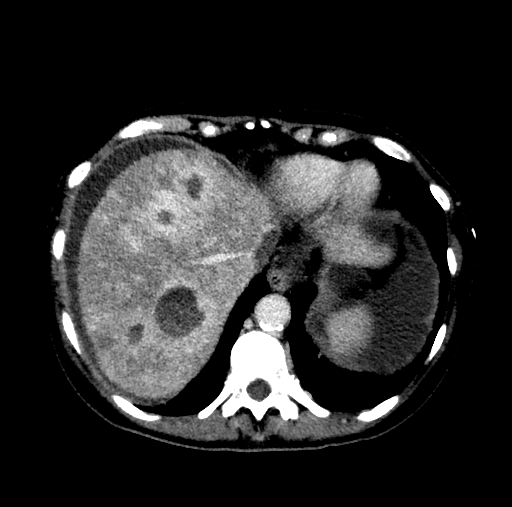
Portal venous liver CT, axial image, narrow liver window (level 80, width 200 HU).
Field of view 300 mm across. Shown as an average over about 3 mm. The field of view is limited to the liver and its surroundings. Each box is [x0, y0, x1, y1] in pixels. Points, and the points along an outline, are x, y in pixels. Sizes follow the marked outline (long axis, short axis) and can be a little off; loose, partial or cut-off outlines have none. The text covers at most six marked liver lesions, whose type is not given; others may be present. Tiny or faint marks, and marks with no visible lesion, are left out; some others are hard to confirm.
{"findings": "This slice shows at least six marked liver lesions. (1) Hypoattenuating lesion, 30 by 29 mm, mainly in the right lobe, outline 177,287 185,287 194,293 197,304 203,313 203,318 200,323 188,333 181,336 172,336 165,333 158,325 155,317 155,309 161,296 167,291. (2) Hypoattenuating lesion, in the liver, at (136, 187). (3) Poorly enhancing, hypoattenuating lesion in the liver, at (194, 185). (4) 11 by 9 mm hypoattenuating, poorly enhancing focal lesion in the right lobe, outline 138,324 142,327 141,338 133,342 128,337 128,331 132,326. (5) Hypoattenuating lesion in the liver, at (164, 217). It is larger on the slices below. (6) Hypoattenuating lesion, 8 mm, in the right liver lobe, outline 104,336 111,340 111,344 105,348 99,345 99,339. Lesion 6 is too small to characterize.", "appearance": "Lesion 1 is hypoattenuating to the liver parenchyma by about 70 HU (35 versus 105 HU). It is well defined.", "impression": "Multiple liver lesions. All are hypoattenuating to the liver."}